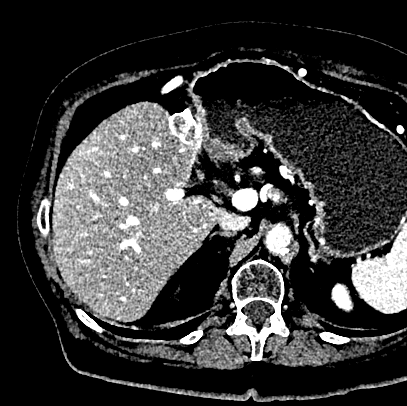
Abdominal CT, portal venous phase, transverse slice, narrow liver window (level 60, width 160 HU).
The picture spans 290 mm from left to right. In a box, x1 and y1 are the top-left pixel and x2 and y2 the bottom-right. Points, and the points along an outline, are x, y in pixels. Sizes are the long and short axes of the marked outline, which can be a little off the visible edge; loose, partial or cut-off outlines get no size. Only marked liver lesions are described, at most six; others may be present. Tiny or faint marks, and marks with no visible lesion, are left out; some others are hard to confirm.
An ovoid heterogeneous lesion is seen in the liver, subcapsular; it measures about 25 by 18 mm on this slice. It contains markedly hyperattenuating material (over 500 HU) at (187, 115). Its bounding box is x1=170 y1=113 x2=198 y2=141.